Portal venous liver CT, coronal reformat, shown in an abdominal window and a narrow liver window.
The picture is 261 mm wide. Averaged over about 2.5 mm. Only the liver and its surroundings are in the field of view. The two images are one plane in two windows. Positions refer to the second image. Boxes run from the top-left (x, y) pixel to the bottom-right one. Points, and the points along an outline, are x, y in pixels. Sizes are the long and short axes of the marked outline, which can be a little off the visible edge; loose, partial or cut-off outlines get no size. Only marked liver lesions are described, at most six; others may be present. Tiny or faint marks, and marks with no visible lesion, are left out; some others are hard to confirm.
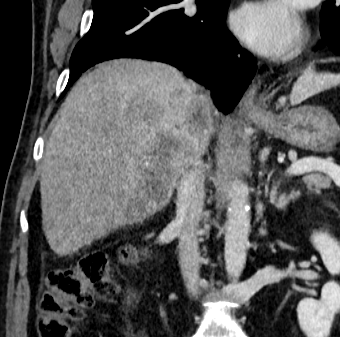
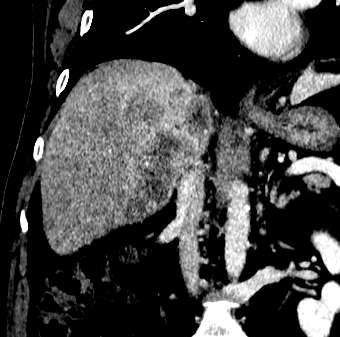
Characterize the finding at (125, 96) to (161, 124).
Hypoattenuating lesion in the right liver lobe, about 28 x 20 mm. It is hypoattenuating to the liver parenchyma by about 25 HU (75 versus 100 HU).
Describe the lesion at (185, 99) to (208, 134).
Ovoid hypoattenuating lesion in the liver, about 28 x 18 mm. Its attenuation is about 55 HU; the adjacent liver is about 100 HU. It enhances only in part, measuring from about 20 to 80 HU.
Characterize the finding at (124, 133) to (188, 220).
Hypoattenuating lesion mainly in the right lobe, about 75 x 33 mm. It measures about 60 HU against about 95 HU in the liver around it. It enhances only in part, measuring from about 30 to 95 HU.